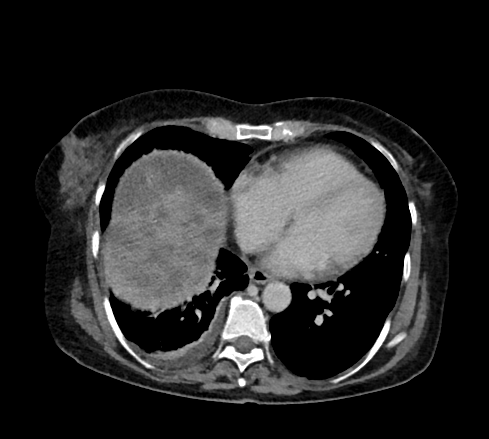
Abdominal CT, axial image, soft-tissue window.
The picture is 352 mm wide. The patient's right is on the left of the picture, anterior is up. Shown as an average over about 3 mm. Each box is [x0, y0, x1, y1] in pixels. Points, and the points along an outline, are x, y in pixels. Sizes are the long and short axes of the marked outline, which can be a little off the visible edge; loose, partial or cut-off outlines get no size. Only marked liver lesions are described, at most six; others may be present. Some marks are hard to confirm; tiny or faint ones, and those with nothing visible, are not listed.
{"findings": "A large lobulated hypoattenuating lesion is seen in the liver.", "appearance": "It measures about 40 HU against about 65 HU in the liver around it. Its outline is notched, as when neighboring lesions touch.", "position": "It lies at (165, 270).", "impression": "Large lobulated hypoattenuating lesion in the liver on this slice."}